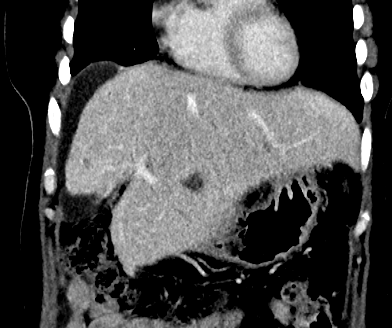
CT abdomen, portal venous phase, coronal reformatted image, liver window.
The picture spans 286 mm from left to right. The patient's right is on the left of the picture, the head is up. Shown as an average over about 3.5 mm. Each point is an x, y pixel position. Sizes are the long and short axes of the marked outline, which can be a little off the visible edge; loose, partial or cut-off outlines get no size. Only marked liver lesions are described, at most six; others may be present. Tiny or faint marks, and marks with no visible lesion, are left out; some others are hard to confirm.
{"findings": "There is a rounded poorly enhancing, hypoattenuating focal lesion in the liver, measuring about 16 x 14 mm.", "appearance": "Its attenuation is about 45 HU; the adjacent liver is about 100 HU. It is well defined.", "impression": "Rounded poorly enhancing, hypoattenuating focal lesion in the liver, up to 1.6 cm here."}